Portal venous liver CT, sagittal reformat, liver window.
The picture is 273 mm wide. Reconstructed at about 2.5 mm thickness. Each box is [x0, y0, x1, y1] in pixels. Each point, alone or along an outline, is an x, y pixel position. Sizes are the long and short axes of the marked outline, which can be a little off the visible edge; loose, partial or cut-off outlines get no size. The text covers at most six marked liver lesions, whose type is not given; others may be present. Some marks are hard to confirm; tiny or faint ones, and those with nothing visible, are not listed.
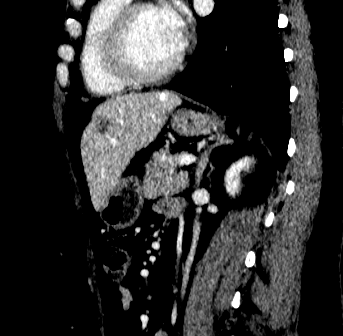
- Findings: A hypoattenuating lesion is seen in the left hepatic lobe; it measures about 14 x 11 mm on this plane.
- Appearance: It measures about 65 HU against about 110 HU in the liver around it.
- Position: [95, 117, 108, 132].
- Impression: Hypoattenuating lesion in the left hepatic lobe, 1.4 cm on this plane.